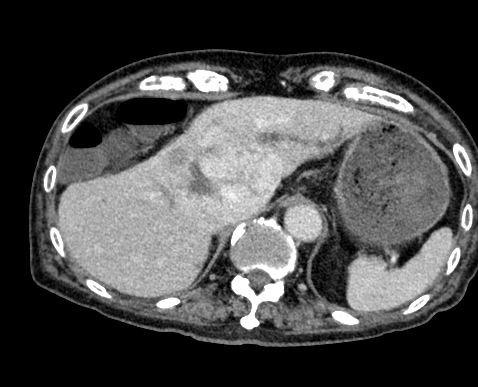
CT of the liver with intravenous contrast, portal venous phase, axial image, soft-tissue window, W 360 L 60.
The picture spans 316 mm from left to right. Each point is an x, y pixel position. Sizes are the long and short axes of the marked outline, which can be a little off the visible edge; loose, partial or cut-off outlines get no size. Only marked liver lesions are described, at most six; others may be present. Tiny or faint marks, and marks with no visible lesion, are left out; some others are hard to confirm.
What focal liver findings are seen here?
There is a large heterogeneously enhancing mass in the liver.
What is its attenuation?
Its values run from about 60 to 185 HU.
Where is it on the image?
Location on the image: (229, 171).